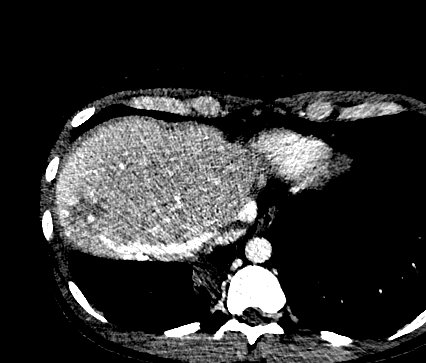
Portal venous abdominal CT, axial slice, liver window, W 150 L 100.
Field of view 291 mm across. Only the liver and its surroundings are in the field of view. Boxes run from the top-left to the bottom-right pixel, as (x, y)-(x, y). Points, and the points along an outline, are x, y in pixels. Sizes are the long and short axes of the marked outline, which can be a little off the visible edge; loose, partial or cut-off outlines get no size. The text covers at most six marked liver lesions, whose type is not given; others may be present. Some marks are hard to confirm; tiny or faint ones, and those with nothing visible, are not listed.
- Findings: This slice shows a hypoattenuating lesion in the right liver lobe.
- Appearance: It measures about 90 HU against about 120 HU in the liver around it.
- Position: It lies at (82, 211).
- Impression: Hypoattenuating lesion in the right liver lobe.